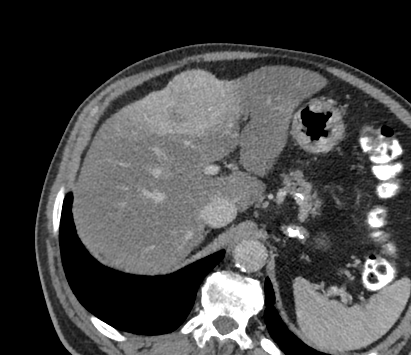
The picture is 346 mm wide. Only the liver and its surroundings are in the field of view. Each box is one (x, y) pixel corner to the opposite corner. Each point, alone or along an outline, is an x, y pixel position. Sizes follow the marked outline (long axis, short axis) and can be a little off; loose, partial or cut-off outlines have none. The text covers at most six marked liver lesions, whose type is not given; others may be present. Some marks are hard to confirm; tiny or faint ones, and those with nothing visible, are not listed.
CT abdomen, transverse slice, abdominal window (level 40, width 400 HU).
Description: A mass is seen in the left hepatic lobe, abutting the liver capsule; it measures about 52 by 44 mm on this slice. Its outline runs through 188,71 199,71 209,75 214,80 217,86 218,95 217,106 208,115 207,125 204,129 200,131 195,131 191,129 188,125 187,119 177,122 172,120 170,117 170,112 172,109 167,101 167,91 170,85 177,78.
IMPRESSION: Mass in the left hepatic lobe, 5.2 cm on this slice.